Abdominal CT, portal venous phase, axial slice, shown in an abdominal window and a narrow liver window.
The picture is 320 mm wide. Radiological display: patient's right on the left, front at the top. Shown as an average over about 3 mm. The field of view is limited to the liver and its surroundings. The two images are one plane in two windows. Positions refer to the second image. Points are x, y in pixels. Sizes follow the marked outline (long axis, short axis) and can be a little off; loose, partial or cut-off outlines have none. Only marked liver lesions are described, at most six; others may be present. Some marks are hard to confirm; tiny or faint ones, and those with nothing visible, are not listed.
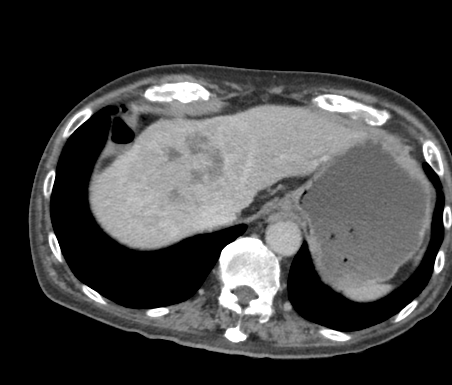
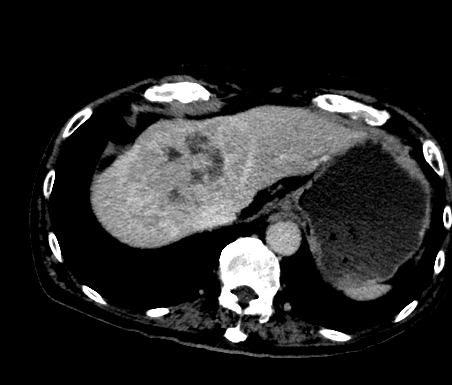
On this image: Large heterogeneously enhancing lesion in the liver. It ranges from about 50 to 120 HU. Location on the image: (175, 175).
Summary: Large heterogeneously enhancing lesion in the liver on this slice.